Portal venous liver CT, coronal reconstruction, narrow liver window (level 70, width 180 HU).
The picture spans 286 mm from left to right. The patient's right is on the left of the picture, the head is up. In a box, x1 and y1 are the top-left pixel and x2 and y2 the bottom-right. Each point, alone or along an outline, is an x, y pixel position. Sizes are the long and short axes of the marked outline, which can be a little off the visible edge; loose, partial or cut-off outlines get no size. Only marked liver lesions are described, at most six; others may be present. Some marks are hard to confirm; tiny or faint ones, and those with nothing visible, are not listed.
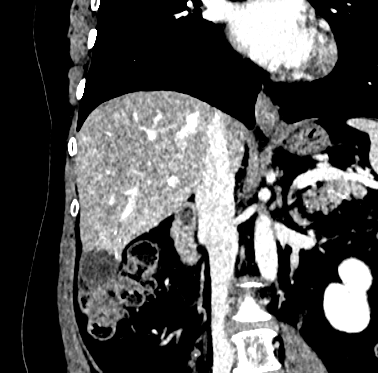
- Findings: A hypoattenuating, poorly enhancing lesion is seen in the right hepatic lobe, abutting the liver capsule; it measures about 35 by 28 mm on this plane.
- Appearance: Its attenuation is about 35 HU; the adjacent liver is about 85 HU.
- Position: Its bounding box is x1=80 y1=249 x2=118 y2=289.
- Impression: Hypoattenuating, poorly enhancing lesion in the right hepatic lobe, up to 3.5 cm here.